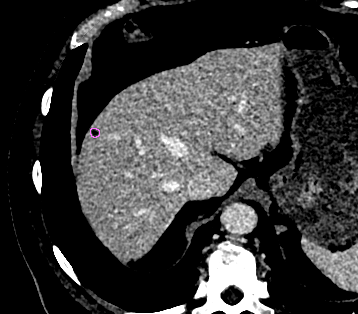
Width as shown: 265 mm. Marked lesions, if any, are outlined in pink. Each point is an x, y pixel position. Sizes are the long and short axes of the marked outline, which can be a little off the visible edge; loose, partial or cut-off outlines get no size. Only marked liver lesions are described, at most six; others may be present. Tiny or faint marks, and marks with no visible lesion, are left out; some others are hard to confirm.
CT abdomen with intravenous contrast, portal venous phase, transverse slice, narrow liver window (level 100, width 160 HU).
{"findings": "Hypoattenuating lesion in the right hepatic lobe, about 6 mm. It is too small to characterize.", "impression": "Hypoattenuating lesion, 6 mm, in the right hepatic lobe."}